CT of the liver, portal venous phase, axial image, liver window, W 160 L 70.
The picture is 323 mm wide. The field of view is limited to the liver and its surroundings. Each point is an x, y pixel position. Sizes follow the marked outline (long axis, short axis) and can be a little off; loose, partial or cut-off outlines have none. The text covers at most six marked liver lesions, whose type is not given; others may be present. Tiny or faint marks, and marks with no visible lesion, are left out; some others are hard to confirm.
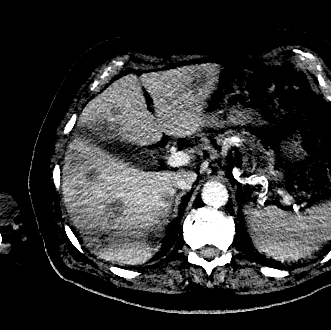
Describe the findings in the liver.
There are at least nine marked areas on this slice; they are parts of at least six liver lesions. (1) Hypoattenuating, poorly enhancing lesion in the right liver lobe, at (103, 128). This slice passes near its lower end. (2a) Poorly enhancing, hypoattenuating part in the right lobe, posteriorly, at (101, 239). (3) Oval hypoattenuating lesion, in the left lobe, at (199, 80). It is larger on the slices above. (2b) Round hypoattenuating, poorly enhancing part, 21 by 19 mm, in the right hepatic lobe, at (115, 208). (2c) Hypoattenuating part in the right liver lobe, posteriorly, abutting the liver capsule, at (154, 238). (4a) Poorly enhancing, hypoattenuating part, in the right liver lobe, at (92, 174). It is larger on the slices below.
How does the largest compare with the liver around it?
Lesion 1's attenuation is about 45 HU; the adjacent liver is about 75 HU.